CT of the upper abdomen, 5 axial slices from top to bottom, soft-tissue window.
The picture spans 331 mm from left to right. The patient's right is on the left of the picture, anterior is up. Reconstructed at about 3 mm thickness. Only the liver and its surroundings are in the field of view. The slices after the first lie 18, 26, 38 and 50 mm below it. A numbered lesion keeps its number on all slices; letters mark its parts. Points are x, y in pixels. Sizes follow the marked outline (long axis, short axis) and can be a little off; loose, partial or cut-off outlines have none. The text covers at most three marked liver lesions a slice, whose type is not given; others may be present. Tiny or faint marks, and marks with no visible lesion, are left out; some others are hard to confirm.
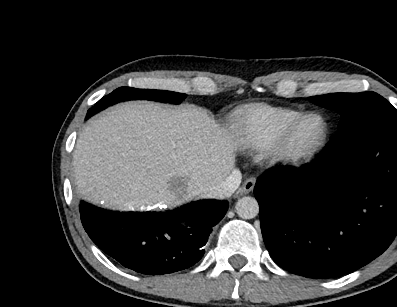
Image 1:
(1) There is a rounded hypoattenuating lesion mainly in the right lobe, measuring about 20 by 18 mm. It measures about 55 HU against about 100 HU in the liver around it.
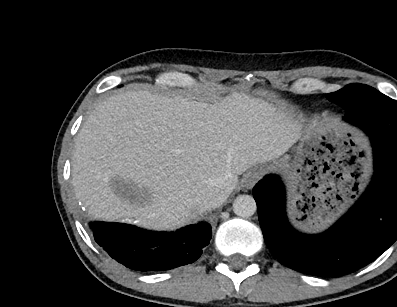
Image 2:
(2) This slice shows a hypoattenuating lesion in the right hepatic lobe, toward the back, about 40 by 20 mm. It measures about 50 HU against about 95 HU in the liver around it.
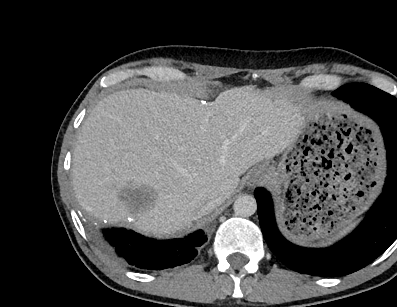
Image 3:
(2) There is a hypoattenuating mass in the right lobe, posteriorly, measuring about 34 by 27 mm. Its attenuation is about 50 HU; the adjacent liver is about 95 HU.
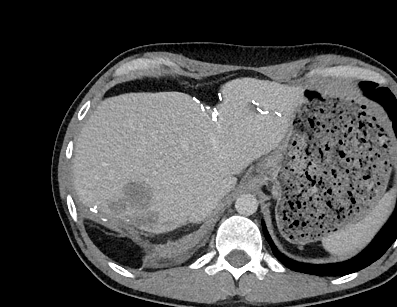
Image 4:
One marked liver lesion appears as two separate parts on this slice. (2a) Hypoattenuating part, 39 by 28 mm, in the right liver lobe, toward the back, at (136, 195). (2b) 20 by 12 mm hypoattenuating part in the right hepatic lobe, toward the back, at (149, 219). Part 2a is hypoattenuating to the liver parenchyma by about 40 HU (50 versus 90 HU).
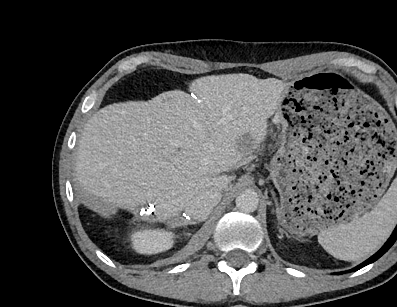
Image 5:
(3) There is a rounded hypoattenuating lesion in the liver, measuring about 20 by 18 mm. Its attenuation is about 55 HU; the adjacent liver is about 100 HU.
Impression: These slices show three marked liver lesions. The largest has a longest axial diameter of 42 mm over all slices, spans 40 mm from top to bottom and holds about 24 mL.